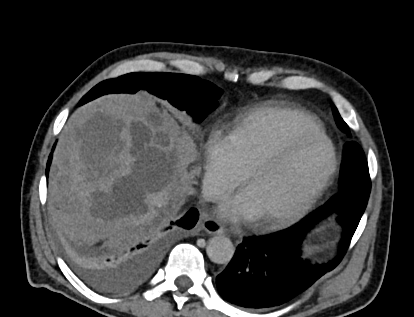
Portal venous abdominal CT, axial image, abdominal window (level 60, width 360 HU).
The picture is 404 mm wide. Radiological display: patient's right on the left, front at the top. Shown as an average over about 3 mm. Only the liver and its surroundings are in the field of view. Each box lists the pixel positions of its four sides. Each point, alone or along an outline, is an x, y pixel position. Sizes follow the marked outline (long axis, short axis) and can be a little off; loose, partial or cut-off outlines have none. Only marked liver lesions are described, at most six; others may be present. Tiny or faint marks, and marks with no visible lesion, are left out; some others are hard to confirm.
One marked liver lesion appears as at least two separate parts on this slice. (1a) Large hypoattenuating part in the liver, at (154, 170). This slice passes near its upper end. (1b) Large oval hypoattenuating part in the liver, at (100, 143). This slice passes near its upper end. Part 1a is hypoattenuating to the liver parenchyma by about 40 HU (15 versus 55 HU). It may consist of adjoining lesions.